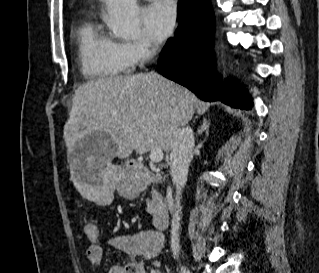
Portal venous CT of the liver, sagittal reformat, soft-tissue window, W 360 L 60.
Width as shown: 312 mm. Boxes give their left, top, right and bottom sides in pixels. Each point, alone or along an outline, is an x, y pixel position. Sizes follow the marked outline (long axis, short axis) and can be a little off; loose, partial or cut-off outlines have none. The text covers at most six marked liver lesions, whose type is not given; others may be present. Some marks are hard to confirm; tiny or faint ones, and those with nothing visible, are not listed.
A large poorly enhancing, hypoattenuating mass is seen in the left lobe. It is hypoattenuating to the liver parenchyma by about 40 HU (35 versus 75 HU). Position: (93, 152).